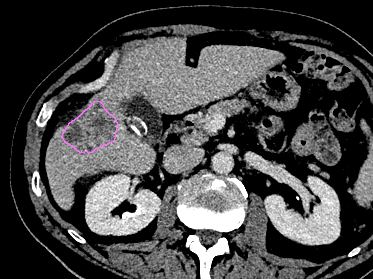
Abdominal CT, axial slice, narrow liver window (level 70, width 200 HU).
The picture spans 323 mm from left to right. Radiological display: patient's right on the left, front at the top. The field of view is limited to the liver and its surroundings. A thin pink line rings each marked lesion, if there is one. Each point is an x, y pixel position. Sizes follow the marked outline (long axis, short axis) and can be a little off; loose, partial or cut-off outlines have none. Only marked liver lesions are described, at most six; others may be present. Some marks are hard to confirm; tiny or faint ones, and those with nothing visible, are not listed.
On this image: This slice shows a hypoattenuating mass lesion in the right lobe, about 48 x 37 mm. Its attenuation is about 60 HU; the adjacent liver is about 80 HU.
Conclusion: Hypoattenuating mass lesion in the right lobe, 4.8 cm on this slice.